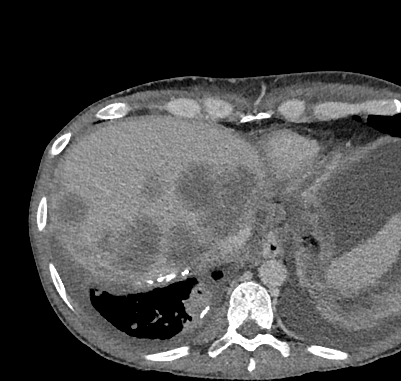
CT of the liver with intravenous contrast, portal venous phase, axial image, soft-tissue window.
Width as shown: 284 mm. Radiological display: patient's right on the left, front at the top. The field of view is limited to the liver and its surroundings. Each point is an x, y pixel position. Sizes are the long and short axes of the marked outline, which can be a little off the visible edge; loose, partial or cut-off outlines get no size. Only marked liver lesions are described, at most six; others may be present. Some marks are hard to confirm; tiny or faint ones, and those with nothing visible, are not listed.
There are three marked areas on this slice; they are parts of two liver lesions. (1a) Large poorly enhancing, hypoattenuating part in the liver, at (223, 199). (2) Round hypoattenuating, poorly enhancing lesion, 2.5 x 2.4 cm, in the right liver lobe, at (71, 209). (1b) 1.8 x 1.4 cm poorly enhancing, hypoattenuating part in the right hepatic lobe, at (152, 188). Part 1a measures about 40 HU against about 80 HU in the liver around it. Its outline is notched, as when neighboring lesions touch.